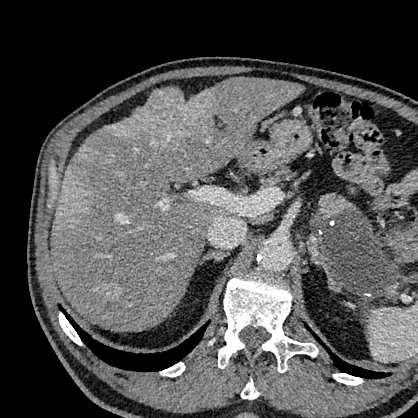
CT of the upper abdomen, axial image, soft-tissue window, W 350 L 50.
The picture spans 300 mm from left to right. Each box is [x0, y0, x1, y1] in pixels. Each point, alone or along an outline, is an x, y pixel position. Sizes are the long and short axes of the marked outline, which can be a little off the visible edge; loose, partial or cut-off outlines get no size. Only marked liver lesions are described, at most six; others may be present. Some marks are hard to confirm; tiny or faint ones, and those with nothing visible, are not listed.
- Findings: This slice shows a rounded hyperattenuating lesion in the right hepatic lobe, posteriorly, about 14 x 12 mm.
- Appearance: It measures about 85 HU against about 55 HU in the liver around it.
- Position: Its outline runs through 107,283 114,283 119,288 120,295 117,299 110,300 103,294 103,287.
- Impression: Rounded hyperattenuating lesion, 1.4 cm, in the right hepatic lobe.